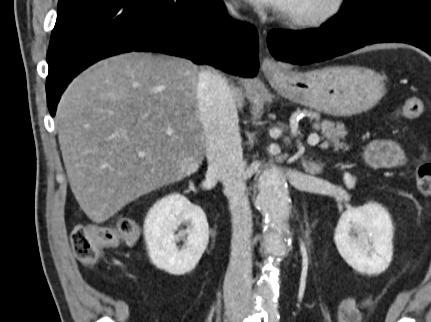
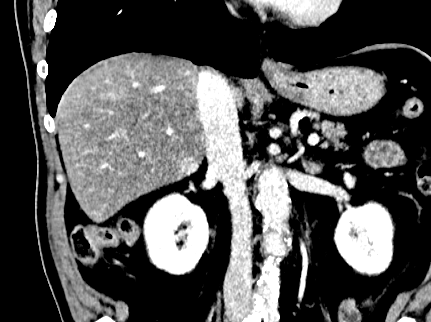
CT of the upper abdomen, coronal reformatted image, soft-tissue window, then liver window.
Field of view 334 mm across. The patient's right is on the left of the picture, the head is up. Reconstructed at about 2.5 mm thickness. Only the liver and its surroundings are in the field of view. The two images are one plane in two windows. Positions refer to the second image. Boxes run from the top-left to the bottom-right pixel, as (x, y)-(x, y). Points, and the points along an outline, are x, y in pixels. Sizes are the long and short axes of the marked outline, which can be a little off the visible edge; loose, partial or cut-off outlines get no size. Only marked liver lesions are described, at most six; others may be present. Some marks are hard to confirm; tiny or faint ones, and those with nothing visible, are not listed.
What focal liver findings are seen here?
There is a round hyperattenuating lesion in the right lobe, abutting the liver capsule, measuring about 14 x 12 mm.
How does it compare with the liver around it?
Its attenuation is about 90 HU; the adjacent liver is about 50 HU.
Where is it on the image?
Its edge follows (184, 159) (191, 159) (197, 164) (197, 167) (192, 170) (192, 173) (182, 173) (182, 170) (184, 169) (182, 167) (182, 161).